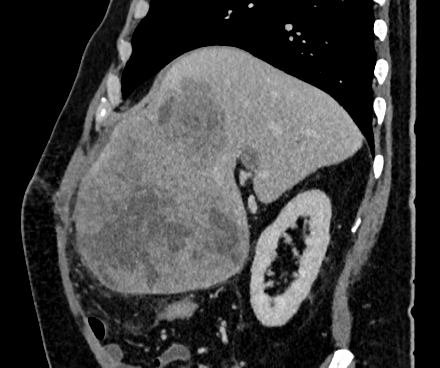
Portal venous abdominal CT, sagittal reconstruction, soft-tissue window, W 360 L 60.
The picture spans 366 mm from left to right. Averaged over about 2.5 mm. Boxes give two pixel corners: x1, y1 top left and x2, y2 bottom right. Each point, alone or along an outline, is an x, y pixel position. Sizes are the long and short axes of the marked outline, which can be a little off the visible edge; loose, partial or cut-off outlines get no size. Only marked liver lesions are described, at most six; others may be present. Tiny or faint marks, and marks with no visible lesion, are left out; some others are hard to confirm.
On this image: This plane shows a large hypoattenuating lesion in the liver, subcapsular. It is hypoattenuating to the liver parenchyma by about 35 HU (55 versus 90 HU). It is partially enhancing, ranging from about 15 to 85 HU. Location on the image: (152, 220).
IMPRESSION: Large hypoattenuating lesion in the liver.